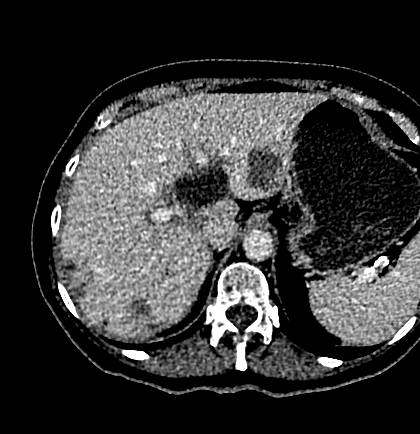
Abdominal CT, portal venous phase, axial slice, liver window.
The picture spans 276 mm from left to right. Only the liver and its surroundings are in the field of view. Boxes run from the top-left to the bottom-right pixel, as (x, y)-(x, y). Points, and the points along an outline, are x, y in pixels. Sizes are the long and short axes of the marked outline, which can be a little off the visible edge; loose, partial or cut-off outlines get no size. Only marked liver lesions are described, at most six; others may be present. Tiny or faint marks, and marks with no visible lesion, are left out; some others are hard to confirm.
FINDINGS: Five focal liver lesions are marked on this slice. (1) Hypoattenuating lesion, in the liver, at (196, 191). (2) 2.9 x 2.5 cm round poorly enhancing, hypoattenuating lesion mainly in the left lobe, within (247, 149)-(282, 190). (3) 1.4 x 1.2 cm rounded hypoattenuating, poorly enhancing lesion in the right liver lobe, toward the back, within (130, 298)-(149, 315). (4) Hypoattenuating lesion, in the right liver lobe, posteriorly, at (152, 326). It is larger on the slices above. (5) Hypoattenuating focal lesion in the right liver lobe, at (70, 267). Lesion 1's attenuation is about 25 HU; the adjacent liver is about 100 HU. It enhances only in part.
IMPRESSION: Five liver lesions in both lobes on this slice. All are hypoattenuating to the liver.